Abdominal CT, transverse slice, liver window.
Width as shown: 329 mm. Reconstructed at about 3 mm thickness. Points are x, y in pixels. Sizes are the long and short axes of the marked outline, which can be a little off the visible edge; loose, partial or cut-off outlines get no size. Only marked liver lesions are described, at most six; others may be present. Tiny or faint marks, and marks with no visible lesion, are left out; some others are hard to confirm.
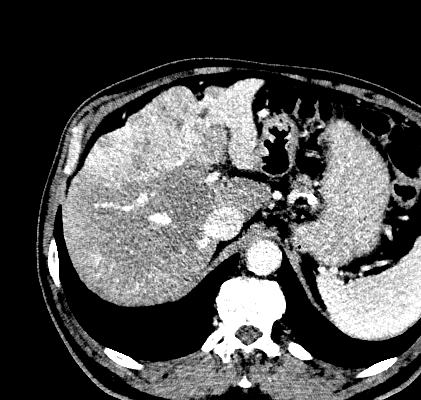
- Findings: This slice shows at least three marked areas, which belong to at least two liver lesions. (1a) Large almost isoattenuating part in the liver, at (154, 140). (1b) Part in the left liver lobe, at (213, 136). (2) 8 mm hypoattenuating lesion in the left lobe, at (203, 113). Lesion 2 is too small to characterize.
- Appearance: Part 1a's attenuation is about 95 HU; the adjacent liver is about 90 HU.
- Impression: Multiple liver lesions.